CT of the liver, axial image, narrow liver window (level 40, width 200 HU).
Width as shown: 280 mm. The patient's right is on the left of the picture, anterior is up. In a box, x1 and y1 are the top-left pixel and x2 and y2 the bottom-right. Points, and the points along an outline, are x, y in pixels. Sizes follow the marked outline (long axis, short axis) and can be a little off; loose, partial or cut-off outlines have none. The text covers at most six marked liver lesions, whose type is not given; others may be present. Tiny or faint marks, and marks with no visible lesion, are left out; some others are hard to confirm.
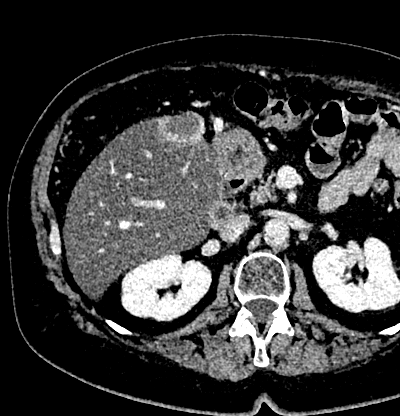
There is a heterogeneous focal lesion in the liver, subcapsular. It is heterogeneous, ranging from about 20 to 80 HU. It lies at (180, 126).